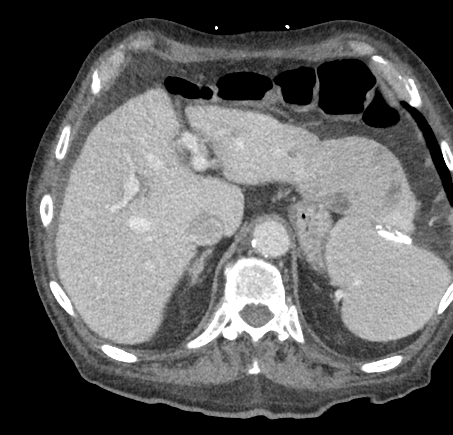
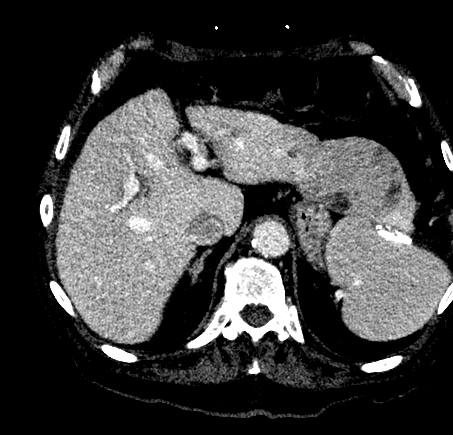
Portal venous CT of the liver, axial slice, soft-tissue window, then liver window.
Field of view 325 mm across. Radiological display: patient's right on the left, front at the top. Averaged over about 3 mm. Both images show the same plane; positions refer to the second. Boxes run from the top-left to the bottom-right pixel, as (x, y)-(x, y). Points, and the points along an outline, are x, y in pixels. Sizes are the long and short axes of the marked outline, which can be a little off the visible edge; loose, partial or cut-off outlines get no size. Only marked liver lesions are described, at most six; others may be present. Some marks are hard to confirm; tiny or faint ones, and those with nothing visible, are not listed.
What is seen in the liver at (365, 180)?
Large mass with heterogeneous contrast enhancement mainly in the left lobe, abutting the liver capsule. Its values run from about 60 to 125 HU.
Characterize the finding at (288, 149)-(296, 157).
Hypoattenuating focal lesion in the left lobe, about 7 mm. At this size it is too small to characterize.